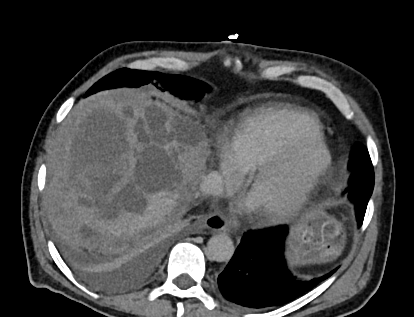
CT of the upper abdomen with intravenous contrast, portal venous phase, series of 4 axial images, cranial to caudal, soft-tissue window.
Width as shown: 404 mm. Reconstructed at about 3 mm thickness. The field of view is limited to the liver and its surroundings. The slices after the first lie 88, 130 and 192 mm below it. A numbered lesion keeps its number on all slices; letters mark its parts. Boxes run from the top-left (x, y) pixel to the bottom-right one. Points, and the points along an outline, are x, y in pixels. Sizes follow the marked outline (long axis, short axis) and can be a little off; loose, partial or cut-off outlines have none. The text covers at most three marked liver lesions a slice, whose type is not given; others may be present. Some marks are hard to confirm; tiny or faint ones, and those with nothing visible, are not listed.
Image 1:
One marked liver lesion appears as three separate parts on this slice. (1a) Large hypoattenuating part in the liver, at (99, 148). It is larger on the slices below. (1b) Oval hypoattenuating part in the right hepatic lobe, toward the back, at (91, 236). It is larger on the slices below. (1c) Round hypoattenuating part, in the liver, at (128, 112). It is larger on the slices below. Part 1a is hypoattenuating to the liver parenchyma by about 30 HU (25 versus 55 HU). It may consist of adjoining lesions.
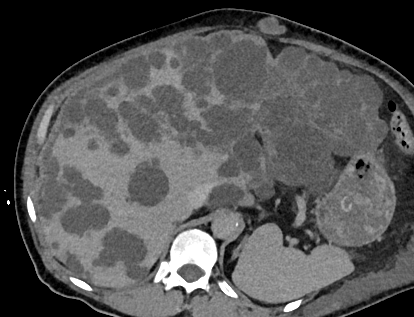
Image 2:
This slice shows eight marked areas, which belong to two liver lesions. (1a) Hypoattenuating part mainly in the left lobe, 31.3 x 14.7 cm overall, within (61, 33) to (380, 192). (1b) Lobulated hypoattenuating part in the right liver lobe, 8.6 x 5.6 cm overall, within (40, 158) to (109, 234). (1c) Lobulated hypoattenuating part, 5.6 x 5.3 cm overall, in the right liver lobe, posteriorly, within (92, 227) to (146, 278). Part 1a is hypoattenuating to the liver parenchyma by about 55 HU (15 versus 70 HU). It could be a cluster of lesions or two adjacent lesions that have merged.
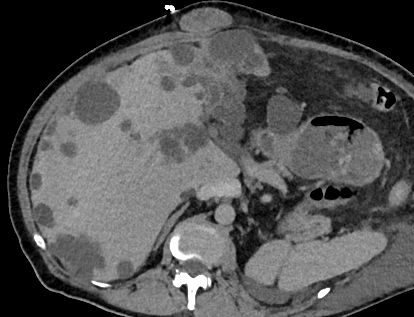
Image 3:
There are at least 14 marked areas on this slice; they are parts of at least four liver lesions. (1a) Large hypoattenuating part, in the left liver lobe, subcapsular, at (216, 74). (1b) 5.6 x 4.2 cm oval hypoattenuating part mainly in the right lobe, within (63, 81) to (119, 124). (1c) Hypoattenuating part, 5.8 x 3.7 cm, in the right hepatic lobe, posteriorly, within (50, 234) to (105, 278). Part 1a measures about 20 HU against about 75 HU in the liver around it. It is partially enhancing, ranging from about 0 to 60 HU.
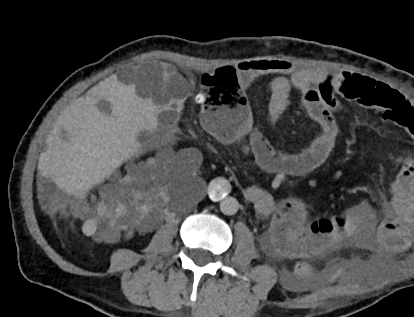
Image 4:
There are five marked areas on this slice; they are parts of four liver lesions. (1a) Large hypoattenuating part, mainly in the left lobe, at (148, 77). It is larger on the slices above. (2) Hypoattenuating focal lesion, 1.8 x 1.3 cm, in the right hepatic lobe, anteriorly, within (96, 99) to (111, 114). (1b) Hypoattenuating part in the liver, at (143, 136). This slice passes near its lower end. Part 1a measures about 15 HU against about 80 HU in the liver around it. Its outline is notched, as when neighboring lesions touch.
IMPRESSION: More than 15 liver lesions are marked in the scan in both lobes.